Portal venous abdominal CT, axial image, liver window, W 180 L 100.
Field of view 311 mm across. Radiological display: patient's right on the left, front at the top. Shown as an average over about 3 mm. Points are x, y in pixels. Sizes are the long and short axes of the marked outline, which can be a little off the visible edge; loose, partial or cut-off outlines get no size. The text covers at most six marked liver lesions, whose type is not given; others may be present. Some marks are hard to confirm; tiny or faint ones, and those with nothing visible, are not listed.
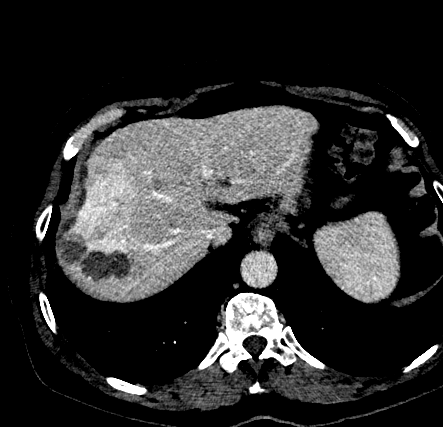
This slice shows a lobulated hypoattenuating, poorly enhancing lesion in the right lobe, about 54 by 21 mm overall. It is hypoattenuating to the liver parenchyma by about 65 HU (55 versus 120 HU). It could be a cluster of lesions or two adjacent lesions that have merged. It is well defined.